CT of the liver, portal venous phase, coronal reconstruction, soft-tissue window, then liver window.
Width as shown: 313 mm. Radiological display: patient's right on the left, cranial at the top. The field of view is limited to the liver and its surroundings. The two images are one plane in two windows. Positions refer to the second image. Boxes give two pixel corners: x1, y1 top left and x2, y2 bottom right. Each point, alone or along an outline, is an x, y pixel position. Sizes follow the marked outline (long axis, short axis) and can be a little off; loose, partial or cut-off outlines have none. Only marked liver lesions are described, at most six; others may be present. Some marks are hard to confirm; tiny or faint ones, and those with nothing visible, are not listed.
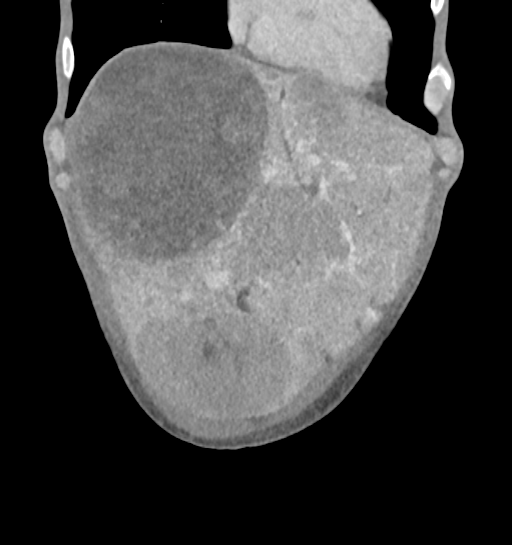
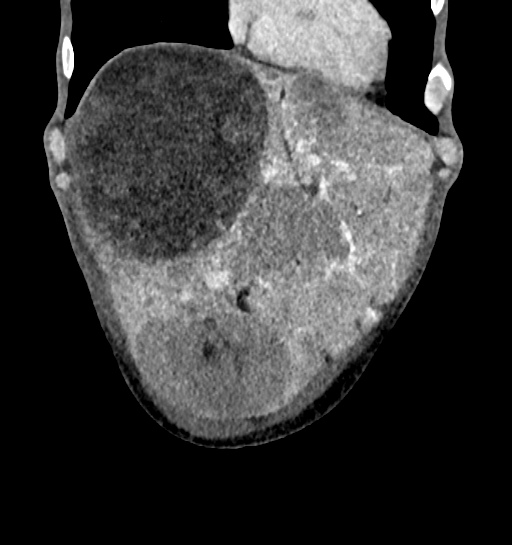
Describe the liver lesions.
This plane shows at least six marked areas, which belong to at least five liver lesions. (1a) Large poorly enhancing, hypoattenuating part, in the liver, subcapsular, at (171, 142). (2) 94 x 64 mm hypoattenuating mass mostly in the left hepatic lobe, within x1=140 y1=314 x2=288 y2=419. (1b) 68 x 55 mm hypoattenuating part in the left liver lobe, within x1=242 y1=183 x2=348 y2=272. (3) Ovoid hypoattenuating mass lesion, 44 x 32 mm, in the left hepatic lobe, within x1=288 y1=69 x2=346 y2=133. (4) Hypoattenuating lesion, in the left hepatic lobe, at (417, 184). Only its margin lies in this plane. (5) Hypoattenuating focal lesion in the left liver lobe, at (271, 75). This plane passes near its edge.
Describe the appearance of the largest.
Part 1a's attenuation is about 40 HU; the adjacent liver is about 105 HU.